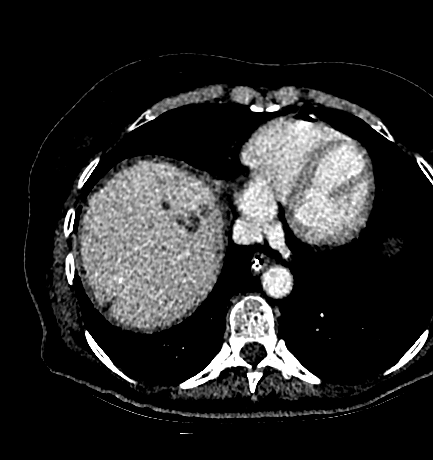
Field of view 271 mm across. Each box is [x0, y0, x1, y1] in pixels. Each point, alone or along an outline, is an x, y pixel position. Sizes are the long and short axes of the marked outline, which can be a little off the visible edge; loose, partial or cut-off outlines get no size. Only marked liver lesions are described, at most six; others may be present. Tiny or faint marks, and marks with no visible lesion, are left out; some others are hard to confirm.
Portal venous abdominal CT, axial image, narrow liver window (level 110, width 180 HU).
- Findings: Three marked liver lesions are seen on this slice. (1) Hypoattenuating focal lesion, in the liver, at (191, 222). This slice passes near its upper end. (2) 0.6 cm hypoattenuating focal lesion in the liver, within [162, 202, 169, 209]. (3) Hypoattenuating lesion, 0.5 cm, in the right liver lobe, posteriorly, within [103, 303, 109, 309]. Lesions 2 and 3 are too small to characterize.
- Appearance: Lesion 1 measures about 75 HU against about 130 HU in the liver around it.
- Impression: Multiple liver lesions. All are hypoattenuating to the liver.